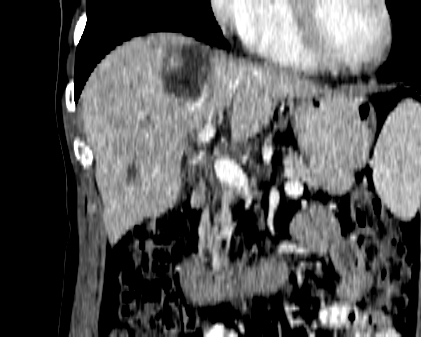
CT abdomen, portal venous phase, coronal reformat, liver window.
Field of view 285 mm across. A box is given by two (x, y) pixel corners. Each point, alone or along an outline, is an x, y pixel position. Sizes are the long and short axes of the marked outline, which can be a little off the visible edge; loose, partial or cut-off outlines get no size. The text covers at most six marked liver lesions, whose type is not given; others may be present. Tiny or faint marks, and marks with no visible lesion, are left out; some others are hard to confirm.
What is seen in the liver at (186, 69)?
Hypoattenuating lesion in the liver, about 4.5 x 3.6 cm. It measures about 50 HU against about 110 HU in the liver around it. It is partially enhancing, ranging from about 30 to 90 HU.
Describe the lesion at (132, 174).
Oval poorly enhancing, hypoattenuating focal lesion in the right liver lobe, about 1.3 x 0.8 cm. It is hypoattenuating to the liver parenchyma by about 55 HU (55 versus 110 HU).